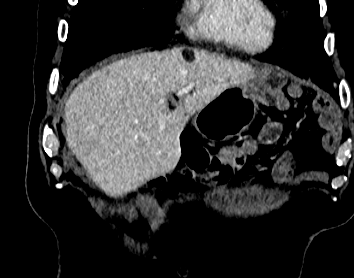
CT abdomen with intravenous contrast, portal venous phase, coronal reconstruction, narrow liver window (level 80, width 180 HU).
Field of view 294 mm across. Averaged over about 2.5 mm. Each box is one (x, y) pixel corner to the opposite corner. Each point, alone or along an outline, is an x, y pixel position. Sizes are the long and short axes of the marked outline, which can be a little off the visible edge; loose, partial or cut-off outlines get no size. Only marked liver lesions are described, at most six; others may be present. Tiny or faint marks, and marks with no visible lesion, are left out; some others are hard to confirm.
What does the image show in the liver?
A hypoattenuating lesion is seen in the left lobe; it measures about 1.3 x 1.0 cm on this plane.
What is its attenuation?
Its attenuation is about 10 HU; the adjacent liver is about 105 HU. Its margin is well defined.
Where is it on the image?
It lies within (182, 48) to (194, 62).